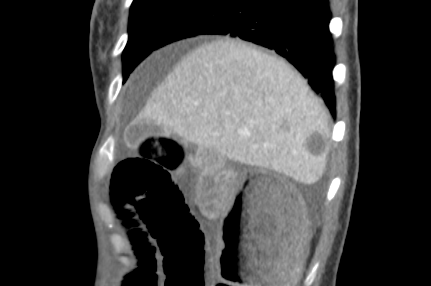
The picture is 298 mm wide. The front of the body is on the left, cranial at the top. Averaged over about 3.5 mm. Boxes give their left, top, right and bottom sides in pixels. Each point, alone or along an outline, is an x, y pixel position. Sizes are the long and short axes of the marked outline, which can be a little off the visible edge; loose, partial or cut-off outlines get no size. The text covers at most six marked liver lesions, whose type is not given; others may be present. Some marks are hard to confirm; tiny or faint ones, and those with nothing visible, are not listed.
Liver CT, portal venous phase, sagittal reformatted image, soft-tissue window.
This plane shows a round hypoattenuating, poorly enhancing lesion in the right liver lobe, posteriorly, about 1.7 x 1.7 cm. It measures about 45 HU against about 130 HU in the liver around it. Position: left=305, top=132, right=328, bottom=155.